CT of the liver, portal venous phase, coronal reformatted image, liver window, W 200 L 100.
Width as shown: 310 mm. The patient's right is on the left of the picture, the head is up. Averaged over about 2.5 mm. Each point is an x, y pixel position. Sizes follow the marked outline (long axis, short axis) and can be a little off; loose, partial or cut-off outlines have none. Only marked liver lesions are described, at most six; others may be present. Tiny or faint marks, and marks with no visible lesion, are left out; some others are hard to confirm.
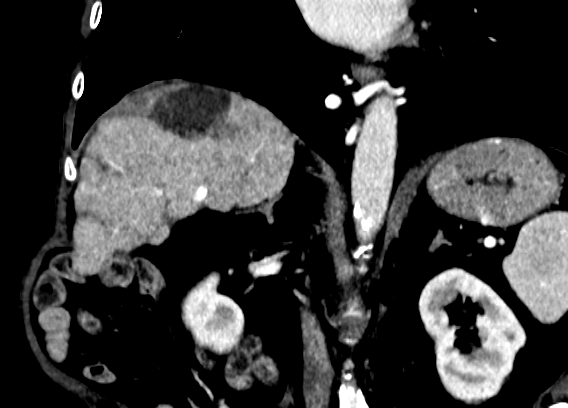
FINDINGS: There is a hypoattenuating, poorly enhancing lesion in the right lobe, abutting the liver capsule, measuring about 45 x 30 mm. Its attenuation is about 35 HU; the adjacent liver is about 120 HU.
Summary: Hypoattenuating, poorly enhancing lesion, 4.5 cm, in the right lobe.